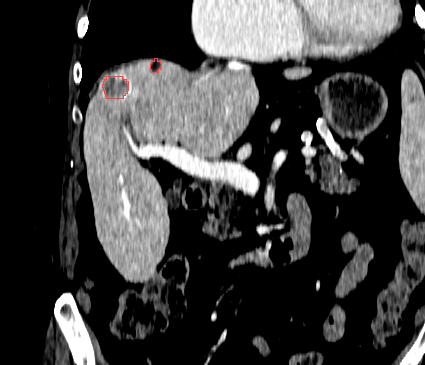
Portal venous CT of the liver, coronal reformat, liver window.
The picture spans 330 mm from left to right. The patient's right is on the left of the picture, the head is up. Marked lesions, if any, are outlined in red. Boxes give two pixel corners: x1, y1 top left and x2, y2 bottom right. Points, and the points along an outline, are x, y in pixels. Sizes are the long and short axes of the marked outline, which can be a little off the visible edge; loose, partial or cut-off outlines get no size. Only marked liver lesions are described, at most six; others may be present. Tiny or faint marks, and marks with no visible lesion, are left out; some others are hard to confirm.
FINDINGS: Two focal liver lesions are marked on this plane. (1) Round hypoattenuating lesion, 19 x 19 mm, in the right lobe, at (115, 87). (2) 10 x 8 mm hypoattenuating focal lesion in the right liver lobe, at (155, 66). Lesion 1 measures about 90 HU against about 125 HU in the liver around it.
Impression: Two liver lesions in the right lobe, the largest 1.9 cm on this plane.